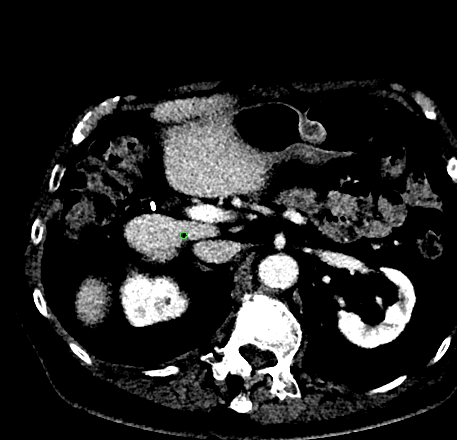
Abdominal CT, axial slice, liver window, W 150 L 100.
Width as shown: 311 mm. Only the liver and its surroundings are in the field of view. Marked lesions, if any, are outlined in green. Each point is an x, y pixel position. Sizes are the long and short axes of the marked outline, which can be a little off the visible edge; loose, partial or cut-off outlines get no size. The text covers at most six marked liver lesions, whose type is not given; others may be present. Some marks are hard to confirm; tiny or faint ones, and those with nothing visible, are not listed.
There is a hypoattenuating lesion in the liver, measuring about 4 mm. It is too small to characterize.